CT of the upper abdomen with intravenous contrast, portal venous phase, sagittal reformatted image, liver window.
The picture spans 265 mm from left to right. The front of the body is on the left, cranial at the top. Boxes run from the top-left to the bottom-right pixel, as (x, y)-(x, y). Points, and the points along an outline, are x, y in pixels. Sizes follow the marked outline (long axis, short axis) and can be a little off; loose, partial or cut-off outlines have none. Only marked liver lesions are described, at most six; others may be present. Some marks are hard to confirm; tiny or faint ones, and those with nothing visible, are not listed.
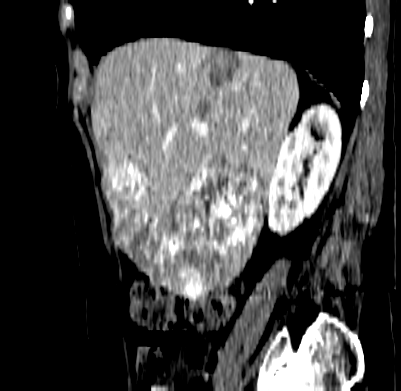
Findings: This plane shows three marked liver lesions. (1) Large heterogeneously enhancing mass lesion, mainly in the right lobe, at (194, 246). (2) Hypoattenuating lesion in the liver, subcapsular, at (219, 68). This plane passes near its edge. (3) Hypoattenuating focal lesion, 12 x 8 mm, in the liver, outline (200, 100) (208, 100) (208, 113) (205, 113) (204, 117) (202, 117) (201, 113) (198, 113) (198, 105) (200, 104). Lesion 1 ranges from about 80 to 200 HU. Its outline is notched, as when neighboring lesions touch.
Impression: Multiple liver lesions.